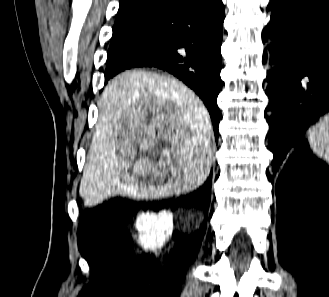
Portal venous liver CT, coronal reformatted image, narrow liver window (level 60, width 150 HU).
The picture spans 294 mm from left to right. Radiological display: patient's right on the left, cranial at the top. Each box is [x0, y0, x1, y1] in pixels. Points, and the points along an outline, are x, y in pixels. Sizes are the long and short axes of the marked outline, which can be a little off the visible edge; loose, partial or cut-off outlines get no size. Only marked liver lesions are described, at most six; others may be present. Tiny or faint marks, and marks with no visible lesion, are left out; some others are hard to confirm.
- Findings: Large hypoattenuating lesion in the right liver lobe, subcapsular.
- Appearance: Its attenuation is about 75 HU; the adjacent liver is about 95 HU.
- Position: (160, 155).
- Impression: Large hypoattenuating lesion in the right liver lobe on this plane.